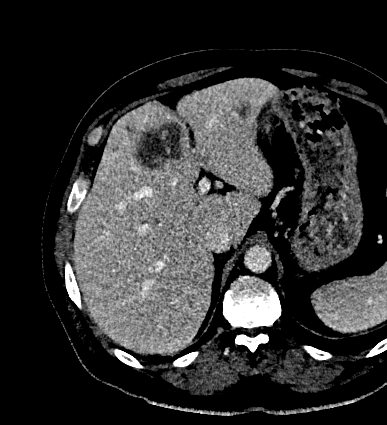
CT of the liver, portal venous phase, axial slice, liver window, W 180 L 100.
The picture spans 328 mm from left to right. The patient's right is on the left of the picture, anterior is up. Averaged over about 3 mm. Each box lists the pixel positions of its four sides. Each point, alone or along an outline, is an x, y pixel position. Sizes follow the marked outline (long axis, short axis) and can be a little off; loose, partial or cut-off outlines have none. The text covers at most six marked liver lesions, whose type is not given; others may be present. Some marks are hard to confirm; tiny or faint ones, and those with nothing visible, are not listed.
This slice shows two marked liver lesions. (1) Oval poorly enhancing, hypoattenuating lesion, 48 by 35 mm, in the liver, within left=135, top=123, right=183, bottom=169. (2) 13 by 12 mm round hypoattenuating lesion in the left lobe, within left=236, top=103, right=249, bottom=117. Lesion 1's attenuation is about 45 HU; the adjacent liver is about 105 HU.